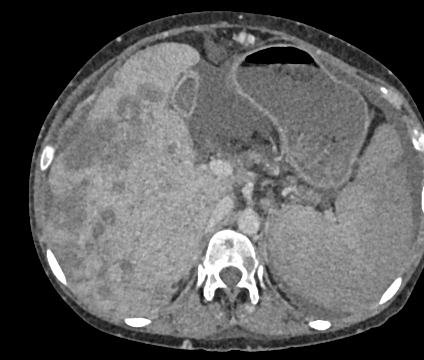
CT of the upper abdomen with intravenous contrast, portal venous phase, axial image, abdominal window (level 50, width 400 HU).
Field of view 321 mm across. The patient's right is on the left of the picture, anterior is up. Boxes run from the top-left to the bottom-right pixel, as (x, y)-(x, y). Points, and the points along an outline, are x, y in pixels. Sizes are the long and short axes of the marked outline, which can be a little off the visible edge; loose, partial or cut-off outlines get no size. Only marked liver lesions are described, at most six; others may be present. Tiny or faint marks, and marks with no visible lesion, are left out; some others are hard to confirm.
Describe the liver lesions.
This slice shows at least seven marked areas, which belong to at least three liver lesions. (1a) Lobulated hypoattenuating, poorly enhancing part mainly in the right lobe, 93 by 47 mm overall, outline (141, 83) (156, 86) (163, 95) (162, 99) (152, 105) (143, 116) (144, 147) (131, 157) (128, 167) (119, 173) (98, 164) (78, 170) (68, 170) (64, 165) (62, 155) (70, 136) (88, 122) (115, 117) (118, 100) (132, 92). (1b) Large hypoattenuating part, in the right lobe, at (72, 210). (1c) 14 by 12 mm round hypoattenuating part in the right hepatic lobe, toward the back, within (152, 284)-(169, 299). (2) 11 by 10 mm round poorly enhancing, hypoattenuating lesion in the right hepatic lobe, within (112, 181)-(124, 193). (1d) Poorly enhancing, hypoattenuating part in the right liver lobe, posteriorly, at (70, 246). (3) Hypoattenuating lesion, 8 mm, in the liver, within (166, 145)-(174, 153). Lesion 3 is too small to characterize.
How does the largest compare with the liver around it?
Part 1a's attenuation is about 55 HU; the adjacent liver is about 95 HU. It could be a cluster of lesions or two adjacent lesions that have merged.